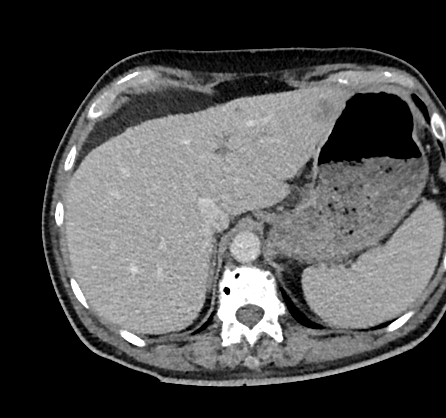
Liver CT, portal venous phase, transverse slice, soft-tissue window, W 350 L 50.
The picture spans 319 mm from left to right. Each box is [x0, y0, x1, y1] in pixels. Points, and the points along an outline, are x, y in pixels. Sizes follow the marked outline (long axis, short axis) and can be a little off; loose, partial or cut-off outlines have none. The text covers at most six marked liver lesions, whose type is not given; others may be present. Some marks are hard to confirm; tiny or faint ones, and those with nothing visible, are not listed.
On this image: A hypoattenuating lesion is seen in the left lobe; it measures about 1.7 x 1.6 cm on this slice. Its attenuation is about 60 HU; the adjacent liver is about 90 HU. Its outline runs through 321,100 328,101 334,108 335,114 328,121 316,121 312,117 313,111.
Impression: Hypoattenuating lesion, 1.7 cm, in the left lobe.